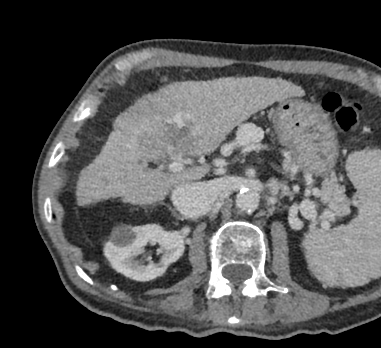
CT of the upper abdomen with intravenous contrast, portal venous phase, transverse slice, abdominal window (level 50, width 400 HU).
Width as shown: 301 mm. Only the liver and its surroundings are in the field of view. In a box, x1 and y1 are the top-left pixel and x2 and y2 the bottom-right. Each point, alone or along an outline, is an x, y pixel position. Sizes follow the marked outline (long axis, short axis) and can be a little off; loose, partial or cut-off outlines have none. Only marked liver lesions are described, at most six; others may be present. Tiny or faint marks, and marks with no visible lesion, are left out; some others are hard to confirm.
{"findings": "This slice shows a hypoattenuating lesion in the liver, about 45 x 30 mm.", "appearance": "It is hypoattenuating to the liver parenchyma by about 20 HU (75 versus 95 HU).", "position": "It lies within x1=138 y1=123 x2=193 y2=160.", "impression": "Hypoattenuating lesion in the liver, up to 4.5 cm here."}